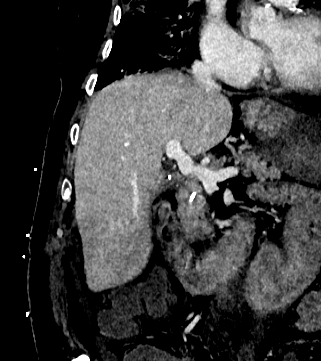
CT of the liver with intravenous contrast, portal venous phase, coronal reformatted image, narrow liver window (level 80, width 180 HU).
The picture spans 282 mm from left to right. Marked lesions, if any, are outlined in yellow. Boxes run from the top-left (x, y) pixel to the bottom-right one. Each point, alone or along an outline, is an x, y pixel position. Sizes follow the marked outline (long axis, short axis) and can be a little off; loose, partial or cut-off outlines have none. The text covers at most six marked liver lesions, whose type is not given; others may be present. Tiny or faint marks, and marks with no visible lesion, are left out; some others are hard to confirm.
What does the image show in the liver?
No marked lesion here.